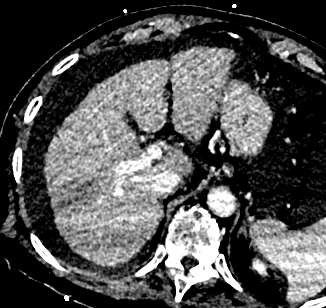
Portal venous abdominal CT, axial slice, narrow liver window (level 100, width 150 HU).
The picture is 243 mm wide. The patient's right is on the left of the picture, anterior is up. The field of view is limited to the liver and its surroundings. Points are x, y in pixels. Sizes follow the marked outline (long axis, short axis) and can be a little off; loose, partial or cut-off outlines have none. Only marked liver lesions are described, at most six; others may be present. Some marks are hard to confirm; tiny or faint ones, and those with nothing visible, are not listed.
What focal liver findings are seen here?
This slice shows a hypoattenuating lesion in the right hepatic lobe.
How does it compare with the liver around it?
It measures about 90 HU against about 110 HU in the liver around it.
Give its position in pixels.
It lies at (74, 197).